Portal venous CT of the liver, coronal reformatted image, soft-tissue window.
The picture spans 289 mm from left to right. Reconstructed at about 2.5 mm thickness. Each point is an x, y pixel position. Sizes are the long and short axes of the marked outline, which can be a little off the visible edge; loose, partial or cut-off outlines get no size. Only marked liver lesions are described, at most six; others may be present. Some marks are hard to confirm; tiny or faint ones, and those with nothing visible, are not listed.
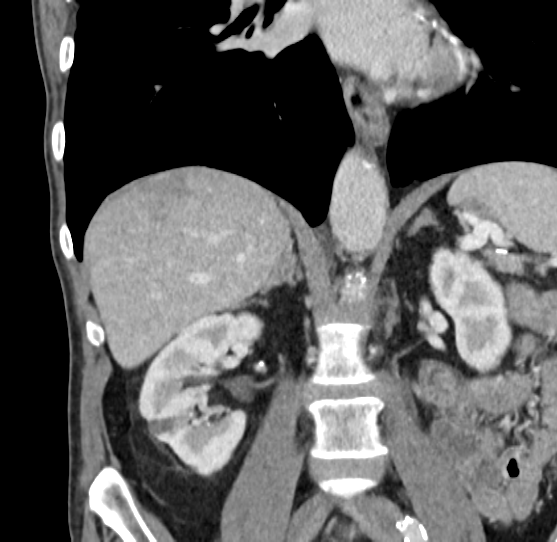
This plane shows a hypoattenuating lesion in the right lobe, subcapsular, about 3.1 x 2.6 cm. Its attenuation is about 75 HU; the adjacent liver is about 100 HU.